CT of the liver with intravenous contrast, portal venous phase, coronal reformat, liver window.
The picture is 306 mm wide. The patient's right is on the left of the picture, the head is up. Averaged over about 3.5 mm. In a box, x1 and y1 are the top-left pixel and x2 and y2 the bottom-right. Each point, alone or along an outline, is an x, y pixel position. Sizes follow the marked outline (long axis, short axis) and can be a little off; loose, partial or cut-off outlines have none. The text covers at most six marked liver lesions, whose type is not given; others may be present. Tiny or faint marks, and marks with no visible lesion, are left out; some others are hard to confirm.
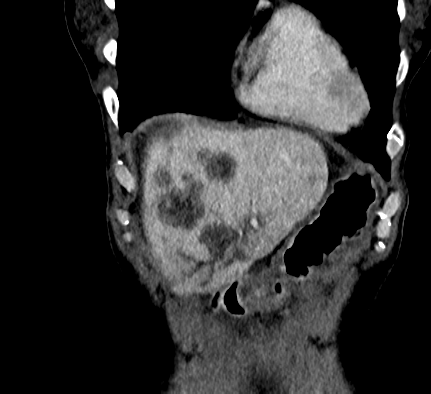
This plane shows three marked liver lesions. (1) Hypoattenuating, poorly enhancing lesion in the liver, 92 by 40 mm overall, outline 158,168 167,169 175,186 183,184 182,178 186,173 202,182 204,215 201,222 217,221 235,228 248,245 250,259 224,268 216,267 208,260 204,245 199,240 199,227 181,229 162,222 153,206 160,192 153,180. (2) 31 by 24 mm ovoid hypoattenuating, poorly enhancing mass in the liver, within x1=197 y1=150 x2=235 y2=182. (3) Poorly enhancing, hypoattenuating lesion in the liver, abutting the liver capsule, at (165, 128). This plane passes near its edge. Lesion 1 is hypoattenuating to the liver parenchyma by about 40 HU (50 versus 90 HU). It may consist of adjoining lesions.